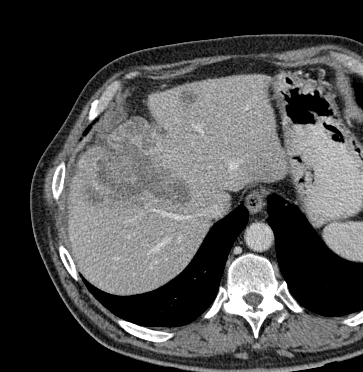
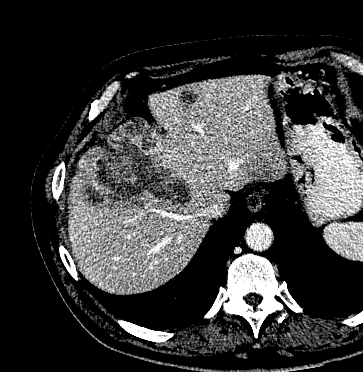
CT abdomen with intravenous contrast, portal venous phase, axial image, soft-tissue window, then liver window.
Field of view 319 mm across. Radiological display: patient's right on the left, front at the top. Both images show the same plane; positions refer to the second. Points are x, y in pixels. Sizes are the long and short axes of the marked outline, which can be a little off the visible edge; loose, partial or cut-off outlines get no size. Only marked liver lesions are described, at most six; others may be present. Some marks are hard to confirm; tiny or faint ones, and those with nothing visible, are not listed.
Description: Two focal liver lesions are marked on this slice. (1) Large hypoattenuating, poorly enhancing mass mainly in the right lobe, at (127, 174). (2) Rounded hypoattenuating, poorly enhancing focal lesion, 16 by 14 mm, in the left lobe, at (188, 97). Lesion 1 measures about 55 HU against about 90 HU in the liver around it. It may consist of adjoining lesions.
Conclusion: Two liver lesions in both lobes on this slice.